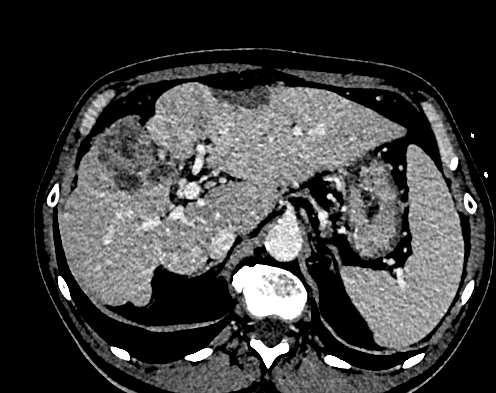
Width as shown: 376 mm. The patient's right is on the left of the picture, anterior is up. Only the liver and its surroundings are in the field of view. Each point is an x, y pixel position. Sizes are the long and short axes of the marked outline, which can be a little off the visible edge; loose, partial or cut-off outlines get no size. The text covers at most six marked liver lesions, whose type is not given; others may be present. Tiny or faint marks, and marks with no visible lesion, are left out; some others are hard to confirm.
CT of the upper abdomen, portal venous phase, axial image, narrow liver window (level 90, width 180 HU).
This slice shows two marked areas that join into one lesion outside it. (1a) Hypoattenuating part, 64 x 54 mm, mostly in the right hepatic lobe, at (128, 157). (1b) 40 x 18 mm poorly enhancing, hypoattenuating part in the left lobe, abutting the liver capsule, at (253, 97). Part 1a's attenuation is about 65 HU; the adjacent liver is about 100 HU. It enhances only in part, measuring from about 30 to 95 HU.